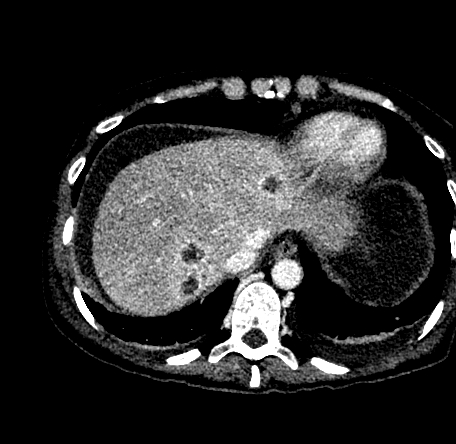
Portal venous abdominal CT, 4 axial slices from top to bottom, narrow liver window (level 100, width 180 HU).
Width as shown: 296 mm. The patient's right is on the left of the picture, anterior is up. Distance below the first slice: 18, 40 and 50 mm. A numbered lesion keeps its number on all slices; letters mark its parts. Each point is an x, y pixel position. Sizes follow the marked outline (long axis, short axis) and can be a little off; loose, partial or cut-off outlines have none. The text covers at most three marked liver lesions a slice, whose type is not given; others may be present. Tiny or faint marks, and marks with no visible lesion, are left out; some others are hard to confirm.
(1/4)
This slice shows three marked liver lesions. (1) Hypoattenuating, poorly enhancing lesion, 14 x 12 mm, in the liver, at (192, 254). (2) Round hypoattenuating focal lesion, 13 x 11 mm, in the left hepatic lobe, at (273, 184). (3) Hypoattenuating, poorly enhancing focal lesion, 12 x 10 mm, in the liver, at (189, 286). Lesion 1's attenuation is about 50 HU; the adjacent liver is about 125 HU.
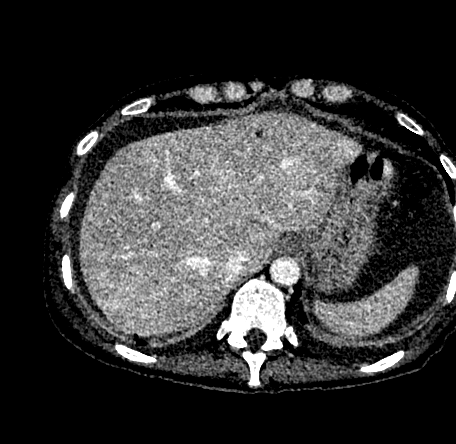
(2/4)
(4) This slice shows a hypoattenuating lesion in the left lobe, about 5 mm. At this size it is too small to characterize. Position: (258, 133).
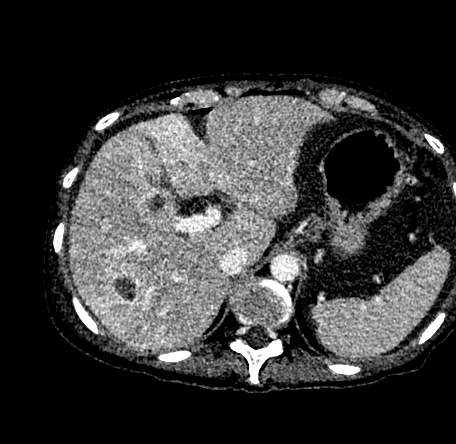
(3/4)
This slice shows at least two marked liver lesions. (5) Ovoid poorly enhancing, hypoattenuating focal lesion, 16 x 12 mm, in the right hepatic lobe, toward the back, at (125, 286). (6) Round hypoattenuating lesion, 11 x 10 mm, in the right liver lobe, at (156, 204). Lesion 5 measures about 60 HU against about 125 HU in the liver around it. Its margin is well defined.
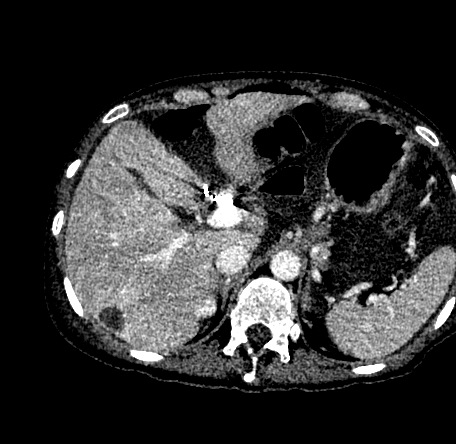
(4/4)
(7) A hypoattenuating, poorly enhancing lesion is seen in the right liver lobe, toward the back; it measures about 17 x 14 mm on this slice. It is hypoattenuating to the liver parenchyma by about 75 HU (45 versus 120 HU). It is well defined.
Conclusion: These slices show seven marked liver lesions in both lobes. The largest is 1.6 x 1.5 x 1.6 cm in extent (transverse x anteroposterior x craniocaudal), about 1.9 mL.